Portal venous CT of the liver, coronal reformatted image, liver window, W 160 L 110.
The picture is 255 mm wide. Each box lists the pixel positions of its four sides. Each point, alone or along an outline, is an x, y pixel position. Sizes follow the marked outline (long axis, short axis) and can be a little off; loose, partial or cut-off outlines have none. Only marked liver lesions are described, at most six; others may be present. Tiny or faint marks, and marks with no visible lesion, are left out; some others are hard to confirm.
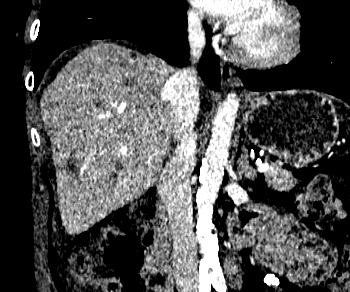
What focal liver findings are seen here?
This plane shows six marked liver lesions. (1) 1.4 x 1.3 cm rounded hypoattenuating lesion in the right lobe, outline (70, 158) (76, 158) (80, 160) (80, 168) (78, 173) (76, 174) (69, 174) (64, 168) (64, 163). (2) 0.6 cm hypoattenuating lesion in the right liver lobe, outline (113, 173) (116, 174) (115, 180) (110, 179) (110, 175). (3) Hypoattenuating lesion, 0.6 cm, in the right lobe, within left=115, top=163, right=121, bottom=169. (4) Hypoattenuating lesion, in the right hepatic lobe, at (124, 64). (5) 0.5 cm hypoattenuating lesion in the right liver lobe, within left=126, top=80, right=131, bottom=85. (6) 0.3 cm hypoattenuating lesion in the right liver lobe, outline (96, 103) (99, 103) (99, 105) (96, 105). At this size, lesions 2, 3, 5 and 6 are too small to characterize.
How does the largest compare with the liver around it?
Lesion 1 measures about 75 HU against about 120 HU in the liver around it.